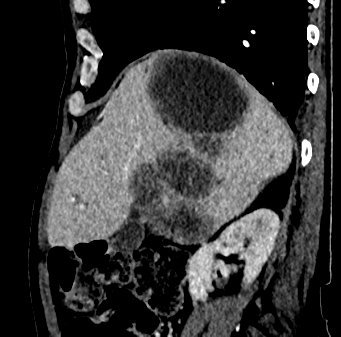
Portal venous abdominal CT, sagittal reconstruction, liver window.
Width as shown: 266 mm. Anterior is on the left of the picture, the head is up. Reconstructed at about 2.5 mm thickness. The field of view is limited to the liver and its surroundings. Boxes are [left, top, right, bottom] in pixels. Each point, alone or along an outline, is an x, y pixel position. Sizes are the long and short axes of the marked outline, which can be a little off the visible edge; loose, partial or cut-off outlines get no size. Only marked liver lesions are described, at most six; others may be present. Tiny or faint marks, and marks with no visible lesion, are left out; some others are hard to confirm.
Findings: Large hypoattenuating, poorly enhancing mass mainly in the right lobe. It is hypoattenuating to the liver parenchyma by about 55 HU (35 versus 90 HU). It may consist of adjoining lesions. It lies at (192, 93).
Conclusion: Large hypoattenuating, poorly enhancing mass mainly in the right lobe on this plane.